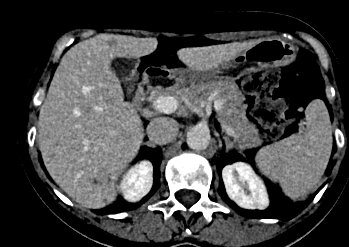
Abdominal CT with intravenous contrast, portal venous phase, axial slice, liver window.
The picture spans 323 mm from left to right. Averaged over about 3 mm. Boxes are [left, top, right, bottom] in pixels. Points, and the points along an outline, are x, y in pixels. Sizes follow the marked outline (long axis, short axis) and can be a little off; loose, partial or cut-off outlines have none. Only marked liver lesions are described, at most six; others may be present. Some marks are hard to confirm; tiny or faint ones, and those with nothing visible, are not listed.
FINDINGS: This slice shows at least two marked liver lesions. (1) 0.8 cm hypoattenuating focal lesion in the liver, outline 111,39 115,40 115,44 112,46 110,46 108,44 108,41. (2) 0.6 cm hypoattenuating lesion in the right liver lobe, posteriorly, within [93, 179, 98, 183]. At this size, both are too small to characterize.
IMPRESSION: Multiple liver lesions, up to 8 mm here.